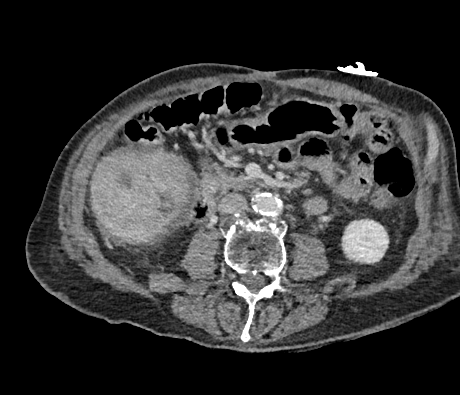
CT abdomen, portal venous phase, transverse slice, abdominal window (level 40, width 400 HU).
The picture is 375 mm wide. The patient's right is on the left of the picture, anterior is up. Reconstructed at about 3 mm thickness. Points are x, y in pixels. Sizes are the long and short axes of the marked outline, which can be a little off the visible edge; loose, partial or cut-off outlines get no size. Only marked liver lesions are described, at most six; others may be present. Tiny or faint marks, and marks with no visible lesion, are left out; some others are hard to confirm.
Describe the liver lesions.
There is a large mass lesion in the right liver lobe.
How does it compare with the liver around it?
It shows heterogeneous contrast enhancement, from about 40 to 105 HU.
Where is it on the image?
It lies at (148, 193).